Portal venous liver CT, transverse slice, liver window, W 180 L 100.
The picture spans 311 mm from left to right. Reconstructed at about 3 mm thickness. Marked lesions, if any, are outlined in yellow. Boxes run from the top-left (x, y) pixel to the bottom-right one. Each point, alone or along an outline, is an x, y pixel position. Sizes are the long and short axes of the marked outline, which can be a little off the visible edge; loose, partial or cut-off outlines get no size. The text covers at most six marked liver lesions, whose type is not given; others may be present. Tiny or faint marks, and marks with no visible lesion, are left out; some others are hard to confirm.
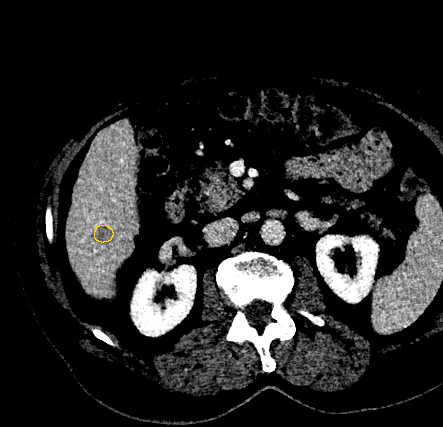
Description: There is a rounded hypoattenuating lesion in the right hepatic lobe, measuring about 1.3 x 1.1 cm. It is hypoattenuating to the liver parenchyma by about 25 HU (90 versus 115 HU).
Impression: Rounded hypoattenuating lesion in the right hepatic lobe, up to 1.3 cm here.